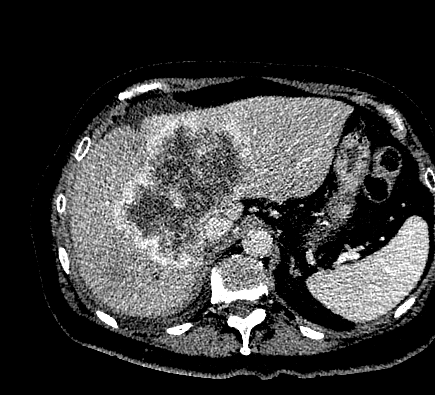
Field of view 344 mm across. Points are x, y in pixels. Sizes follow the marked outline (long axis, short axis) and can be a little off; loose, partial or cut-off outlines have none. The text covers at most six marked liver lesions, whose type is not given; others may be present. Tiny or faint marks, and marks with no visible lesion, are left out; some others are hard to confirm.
Liver CT with intravenous contrast, portal venous phase, axial image, liver window, W 200 L 70.
This slice shows a large mass lesion with heterogeneous enhancement in the liver. It is partially enhancing, ranging from about 10 to 125 HU. It lies at (191, 175).